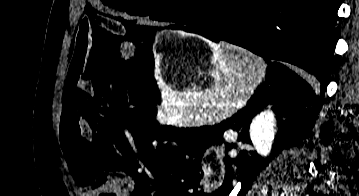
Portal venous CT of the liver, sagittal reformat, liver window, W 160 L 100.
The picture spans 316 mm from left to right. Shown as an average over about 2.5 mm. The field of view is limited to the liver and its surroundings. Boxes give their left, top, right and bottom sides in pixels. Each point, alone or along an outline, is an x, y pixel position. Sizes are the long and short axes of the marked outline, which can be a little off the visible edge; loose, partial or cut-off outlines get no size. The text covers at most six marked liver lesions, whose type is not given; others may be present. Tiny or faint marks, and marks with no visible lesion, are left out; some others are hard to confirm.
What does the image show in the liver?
There is a hypoattenuating lesion in the liver, measuring about 65 by 51 mm.
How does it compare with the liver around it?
It is hypoattenuating to the liver parenchyma by about 90 HU (40 versus 130 HU). It enhances only in part, measuring from about 15 to 85 HU.
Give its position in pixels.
Position: left=156, top=31, right=213, bottom=95.